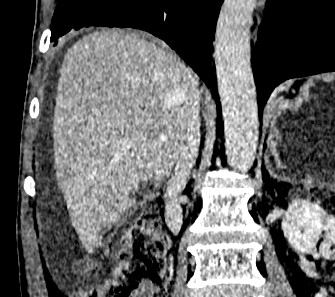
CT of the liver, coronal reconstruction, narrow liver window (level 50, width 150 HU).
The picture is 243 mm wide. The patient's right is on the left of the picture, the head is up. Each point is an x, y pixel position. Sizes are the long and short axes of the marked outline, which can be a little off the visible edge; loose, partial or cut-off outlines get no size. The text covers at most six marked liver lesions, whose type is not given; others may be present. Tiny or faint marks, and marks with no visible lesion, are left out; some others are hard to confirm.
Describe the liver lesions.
This plane shows two marked liver lesions. (1) 25 x 13 mm hypoattenuating focal lesion in the right lobe, at (145, 187). (2) Hypoattenuating lesion, in the right lobe, at (105, 233).
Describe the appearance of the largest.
Lesion 1 measures about 25 HU against about 70 HU in the liver around it.